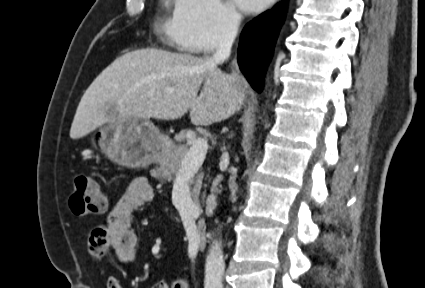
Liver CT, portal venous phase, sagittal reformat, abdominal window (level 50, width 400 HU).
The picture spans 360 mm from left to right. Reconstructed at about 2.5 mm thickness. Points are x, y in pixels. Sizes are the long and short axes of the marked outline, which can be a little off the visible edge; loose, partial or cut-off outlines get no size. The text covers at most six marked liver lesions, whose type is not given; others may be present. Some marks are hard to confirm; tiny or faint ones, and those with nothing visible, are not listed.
This plane shows a poorly enhancing, hypoattenuating lesion in the left liver lobe, about 16 x 13 mm. Its attenuation is about 55 HU; the adjacent liver is about 105 HU.